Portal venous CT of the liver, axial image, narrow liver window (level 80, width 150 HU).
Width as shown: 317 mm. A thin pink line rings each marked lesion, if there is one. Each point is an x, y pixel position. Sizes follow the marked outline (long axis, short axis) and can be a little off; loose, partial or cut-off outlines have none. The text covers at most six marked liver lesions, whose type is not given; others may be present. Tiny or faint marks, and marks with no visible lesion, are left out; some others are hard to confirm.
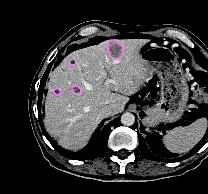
{"findings": "Four focal liver lesions are marked on this slice. (1) 28 x 20 mm oval hypoattenuating lesion in the left liver lobe, at (115, 49). (2) Poorly enhancing, hypoattenuating focal lesion, 12 x 9 mm, in the right liver lobe, at (76, 89). (3) 8 mm hypoattenuating lesion in the right liver lobe, at (56, 91). (4) 8 mm hypoattenuating lesion in the liver, at (72, 61). Lesions 3 and 4 are too small to characterize.", "appearance": "Lesion 1 measures about 70 HU against about 100 HU in the liver around it.", "impression": "Multiple liver lesions in both lobes, up to 2.8 cm here. All are hypoattenuating to the liver."}